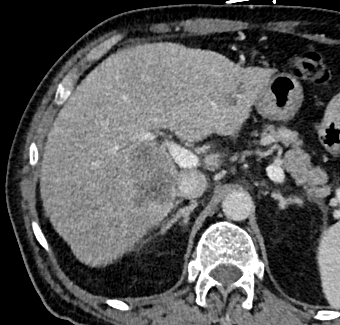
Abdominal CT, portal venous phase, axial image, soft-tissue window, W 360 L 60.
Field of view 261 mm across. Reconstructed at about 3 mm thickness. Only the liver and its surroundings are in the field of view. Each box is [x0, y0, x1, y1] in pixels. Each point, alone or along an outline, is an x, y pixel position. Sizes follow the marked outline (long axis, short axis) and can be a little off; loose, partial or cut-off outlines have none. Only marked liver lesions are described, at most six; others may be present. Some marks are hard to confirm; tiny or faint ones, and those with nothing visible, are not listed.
This slice shows a poorly enhancing, hypoattenuating lesion mostly in the right hepatic lobe, about 50 x 37 mm. It measures about 60 HU against about 90 HU in the liver around it. Location on the image: [131, 143, 174, 206].